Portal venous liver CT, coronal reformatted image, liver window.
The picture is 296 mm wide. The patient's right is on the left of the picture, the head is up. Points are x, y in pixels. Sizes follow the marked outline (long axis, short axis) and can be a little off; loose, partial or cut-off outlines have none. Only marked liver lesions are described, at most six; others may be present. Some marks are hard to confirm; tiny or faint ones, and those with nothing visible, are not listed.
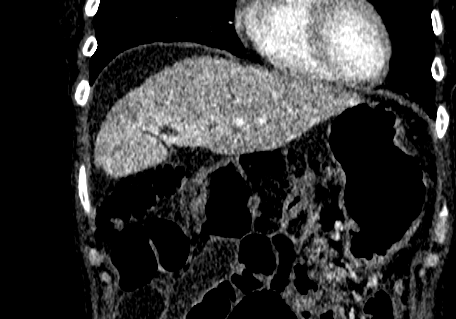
An oval poorly enhancing, hypoattenuating focal lesion is seen in the liver; it measures about 12 by 8 mm on this plane. It is hypoattenuating to the liver parenchyma by about 70 HU (55 versus 125 HU). Its margin is well defined. Location on the image: (168, 131).